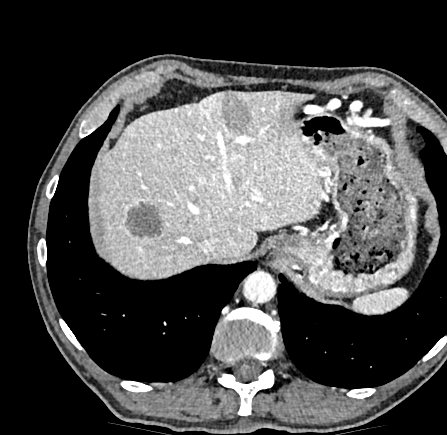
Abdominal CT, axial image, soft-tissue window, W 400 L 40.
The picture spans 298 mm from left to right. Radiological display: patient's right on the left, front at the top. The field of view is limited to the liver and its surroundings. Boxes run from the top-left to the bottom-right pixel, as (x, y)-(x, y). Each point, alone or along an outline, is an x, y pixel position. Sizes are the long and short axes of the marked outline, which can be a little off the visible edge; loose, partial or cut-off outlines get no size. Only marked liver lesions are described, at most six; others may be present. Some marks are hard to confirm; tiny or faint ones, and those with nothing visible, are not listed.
On this image: At least two marked liver lesions are seen on this slice. (1) 25 by 23 mm round hypoattenuating lesion mainly in the right lobe, within (127, 203)-(162, 236). (2) 27 by 19 mm oval hypoattenuating lesion in the left liver lobe, within (222, 94)-(251, 132). Lesion 1 is hypoattenuating to the liver parenchyma by about 95 HU (40 versus 135 HU). It is well circumscribed.
Summary: Multiple liver lesions in both lobes, up to 2.7 cm here.